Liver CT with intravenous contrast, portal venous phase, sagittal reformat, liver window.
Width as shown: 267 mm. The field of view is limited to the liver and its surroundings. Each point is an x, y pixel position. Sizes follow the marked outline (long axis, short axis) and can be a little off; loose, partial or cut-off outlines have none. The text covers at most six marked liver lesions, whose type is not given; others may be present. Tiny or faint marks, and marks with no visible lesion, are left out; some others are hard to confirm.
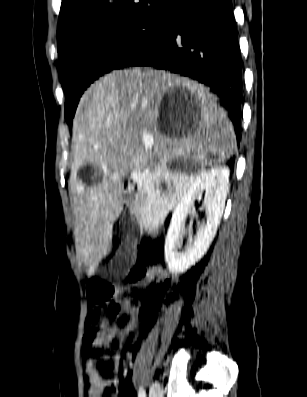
{"findings": "This plane shows at least six marked areas, which belong to at least four liver lesions. (1a) Large part with heterogeneous contrast enhancement in the right lobe, at (181, 170). (1b) Poorly enhancing, hypoattenuating part, 49 x 36 mm, in the right lobe, at (179, 110). (2) Hypoattenuating, poorly enhancing lesion, 23 x 21 mm, in the liver, at (91, 175). (3) Rounded hypoattenuating, poorly enhancing lesion, 12 x 11 mm, in the right hepatic lobe, toward the back, at (212, 156). (4) Poorly enhancing, hypoattenuating focal lesion, in the liver, at (84, 267). (1c) Hypoattenuating part in the right lobe, at (156, 158).", "appearance": "Part 1a's values run from about 45 to 140 HU. It could be a cluster of lesions or two adjacent lesions that have merged.", "impression": "Multiple liver lesions."}